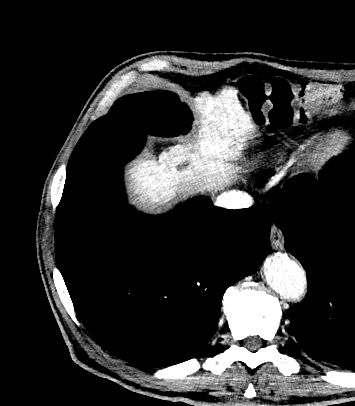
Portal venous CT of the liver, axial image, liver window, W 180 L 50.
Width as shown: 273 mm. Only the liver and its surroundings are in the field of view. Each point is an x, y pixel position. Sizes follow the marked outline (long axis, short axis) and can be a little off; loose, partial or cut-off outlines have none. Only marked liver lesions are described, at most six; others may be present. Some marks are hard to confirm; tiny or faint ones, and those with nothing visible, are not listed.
Findings: This slice shows a lesion in the liver, about 10 by 5 mm. Location on the image: (183, 165).
Conclusion: Lesion, 1.0 cm, in the liver.